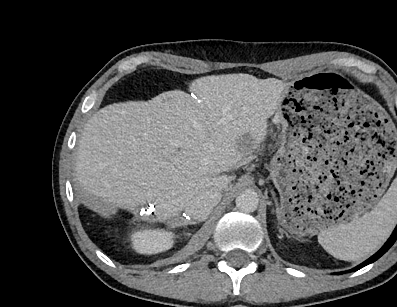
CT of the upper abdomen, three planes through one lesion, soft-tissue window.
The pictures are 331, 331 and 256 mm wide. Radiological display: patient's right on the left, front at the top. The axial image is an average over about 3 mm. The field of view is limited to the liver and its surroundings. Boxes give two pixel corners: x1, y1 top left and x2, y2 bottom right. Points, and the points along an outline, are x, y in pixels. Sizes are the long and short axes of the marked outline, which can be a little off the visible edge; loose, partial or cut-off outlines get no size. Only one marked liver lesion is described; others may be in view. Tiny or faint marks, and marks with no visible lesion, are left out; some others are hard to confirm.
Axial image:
There is a round hypoattenuating lesion in the liver, measuring about 2.0 x 1.8 cm. It is hypoattenuating to the liver parenchyma by about 45 HU (55 versus 100 HU). Its bounding box is x1=235 y1=133 x2=255 y2=156.
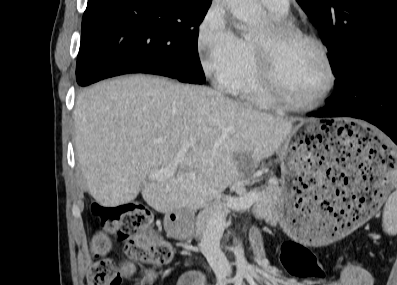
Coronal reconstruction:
2.3 x 1.8 cm. Position: x1=233 y1=151 x2=255 y2=174.
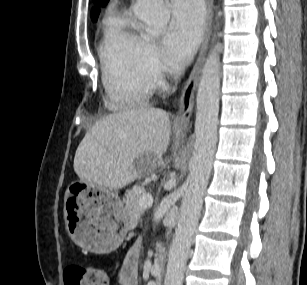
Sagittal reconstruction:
2.3 x 1.8 cm. It lies within x1=133 y1=150 x2=156 y2=174.
Conclusion: The lesion is 1.9 x 2.0 x 2.1 cm in extent (transverse x anteroposterior x craniocaudal), about 3.7 mL.